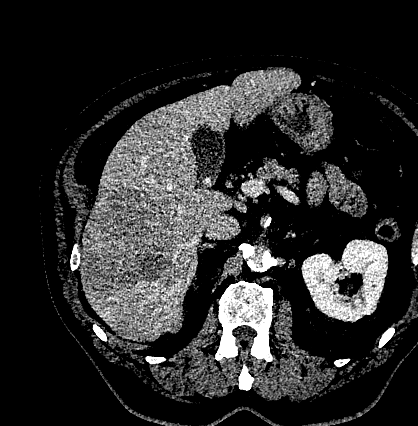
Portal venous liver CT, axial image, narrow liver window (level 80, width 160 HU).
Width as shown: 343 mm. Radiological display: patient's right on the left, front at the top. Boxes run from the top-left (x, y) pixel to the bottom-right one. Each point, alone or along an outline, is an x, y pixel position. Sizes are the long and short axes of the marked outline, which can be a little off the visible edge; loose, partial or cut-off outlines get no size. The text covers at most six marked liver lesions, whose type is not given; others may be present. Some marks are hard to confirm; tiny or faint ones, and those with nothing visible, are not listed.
FINDINGS: Rounded mildly hypoattenuating lesion mainly in the right lobe, about 95 x 87 mm. It measures about 75 HU against about 85 HU in the liver around it. It lies within (85, 187) to (190, 300).
Summary: Rounded mildly hypoattenuating lesion mainly in the right lobe, up to 9.5 cm here.